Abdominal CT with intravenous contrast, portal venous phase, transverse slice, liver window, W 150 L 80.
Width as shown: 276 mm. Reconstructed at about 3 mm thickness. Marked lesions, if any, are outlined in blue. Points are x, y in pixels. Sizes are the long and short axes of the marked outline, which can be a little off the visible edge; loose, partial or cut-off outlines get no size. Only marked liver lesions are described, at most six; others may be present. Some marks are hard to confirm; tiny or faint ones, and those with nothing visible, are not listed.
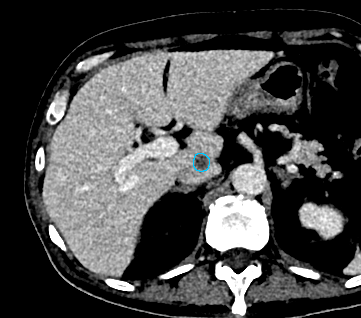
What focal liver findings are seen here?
This slice shows a round poorly enhancing, hypoattenuating lesion in the liver, about 1.3 x 1.2 cm.
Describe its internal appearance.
It is hypoattenuating to the liver parenchyma by about 50 HU (50 versus 100 HU).